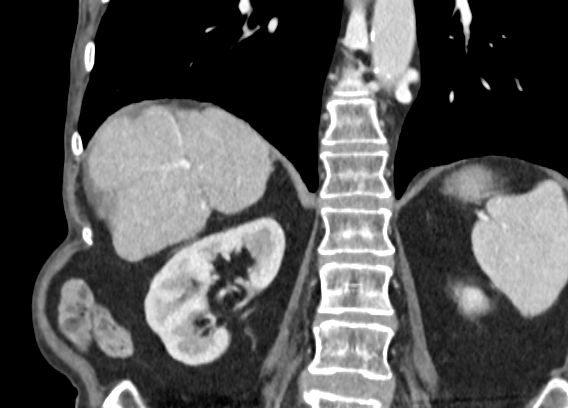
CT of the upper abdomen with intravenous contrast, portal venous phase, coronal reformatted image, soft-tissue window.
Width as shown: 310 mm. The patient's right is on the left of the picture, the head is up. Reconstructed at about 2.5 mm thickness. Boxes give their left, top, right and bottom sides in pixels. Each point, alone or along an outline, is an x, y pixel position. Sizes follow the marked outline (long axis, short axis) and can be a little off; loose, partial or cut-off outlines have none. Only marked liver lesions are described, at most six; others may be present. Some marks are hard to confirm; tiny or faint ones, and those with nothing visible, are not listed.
Hypoattenuating focal lesion in the right hepatic lobe. Position: (135, 110).